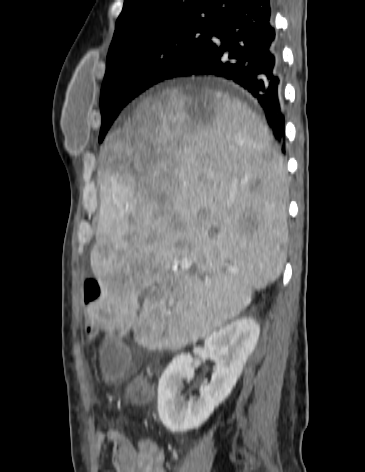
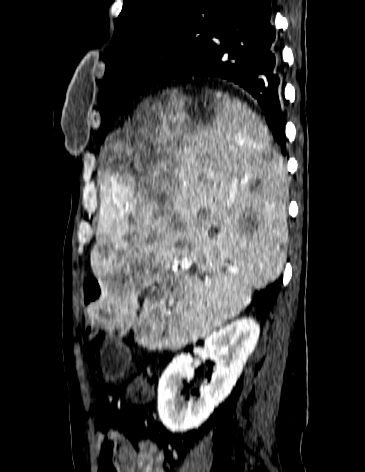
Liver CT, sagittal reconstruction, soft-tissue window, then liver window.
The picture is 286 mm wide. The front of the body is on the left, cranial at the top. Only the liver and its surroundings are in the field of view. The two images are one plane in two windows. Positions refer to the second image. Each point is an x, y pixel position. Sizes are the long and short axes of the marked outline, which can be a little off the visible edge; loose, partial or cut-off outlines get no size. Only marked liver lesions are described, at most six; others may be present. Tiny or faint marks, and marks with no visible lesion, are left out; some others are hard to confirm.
{"findings": "There are eight marked areas on this plane; they are parts of five liver lesions. (1a) Large hypoattenuating part, in the liver, at (134, 150). (1b) Lobulated hypoattenuating part in the right lobe, at (199, 107). (2) Hypoattenuating lesion, 24 x 16 mm, in the right lobe, toward the back, at (248, 223). (1c) Hypoattenuating part in the right lobe, at (184, 248). (3a) 12 x 10 mm hypoattenuating part in the right lobe, at (204, 214). (4) Ovoid hypoattenuating focal lesion, 12 x 9 mm, in the right lobe, toward the back, at (255, 185).", "appearance": "Part 1a is hypoattenuating to the liver parenchyma by about 20 HU (80 versus 100 HU). It is heterogeneous, ranging from about 50 to 105 HU. It could be a cluster of lesions or two adjacent lesions that have merged.", "impression": "Multiple liver lesions. All are hypoattenuating to the liver."}